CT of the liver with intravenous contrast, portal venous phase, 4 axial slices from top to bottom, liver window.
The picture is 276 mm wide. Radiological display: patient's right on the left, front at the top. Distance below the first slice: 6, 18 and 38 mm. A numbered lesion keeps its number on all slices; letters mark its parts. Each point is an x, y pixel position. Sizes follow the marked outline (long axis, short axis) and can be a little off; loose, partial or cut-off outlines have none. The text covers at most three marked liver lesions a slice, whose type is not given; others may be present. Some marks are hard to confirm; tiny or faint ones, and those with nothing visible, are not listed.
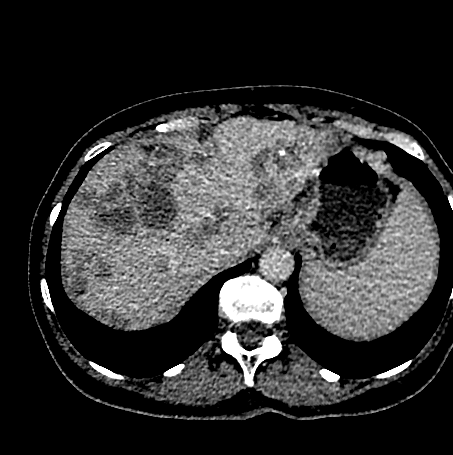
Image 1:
This slice shows at least four marked areas, which belong to at least two liver lesions. (1a) Lobulated hypoattenuating part mainly in the right lobe, 71 x 45 mm overall, at (142, 199). (1b) Hypoattenuating part in the right lobe, abutting the liver capsule, at (84, 269). (2) Lobulated hypoattenuating lesion, in the liver, at (263, 163). Part 1a measures about 55 HU against about 85 HU in the liver around it. It is partially enhancing, ranging from about 20 to 85 HU.
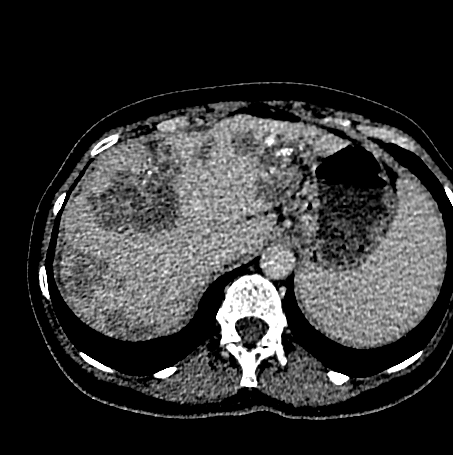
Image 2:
This slice shows five marked areas, which belong to four liver lesions. (1a) Hypoattenuating part mostly in the right hepatic lobe, 66 x 48 mm overall, at (143, 200). (2) Lobulated hypoattenuating mass, mainly in the left lobe, at (275, 181). (1b) Rounded hypoattenuating part, 32 x 31 mm, in the right liver lobe, at (86, 274). Part 1a's attenuation is about 50 HU; the adjacent liver is about 90 HU. It enhances only in part, measuring from about 25 to 85 HU.
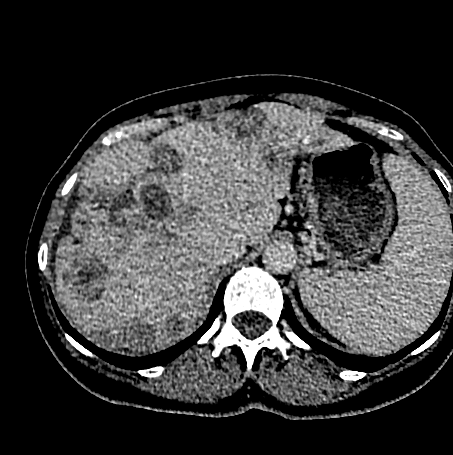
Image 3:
There are at least eight marked areas on this slice; they are parts of at least five liver lesions. (1a) Large hypoattenuating part, mostly in the right hepatic lobe, at (147, 207). (1b) Rounded hypoattenuating part, 29 x 27 mm, in the right lobe, at (86, 277). (2a) 28 x 26 mm hypoattenuating part in the left liver lobe, subcapsular, at (249, 128). Part 1a's attenuation is about 60 HU; the adjacent liver is about 90 HU. It enhances only in part, measuring from about 25 to 95 HU.
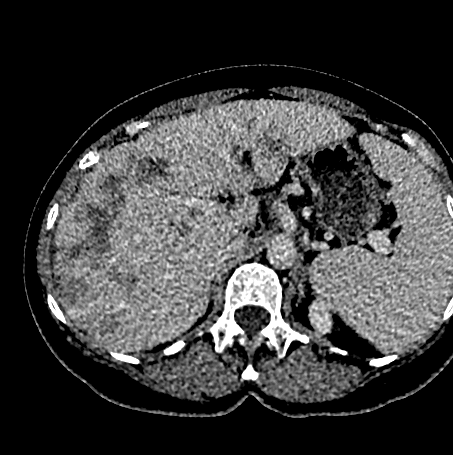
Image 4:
This slice shows at least five marked areas, which belong to at least four liver lesions. (1a) Hypoattenuating part, 87 x 31 mm overall, mostly in the right hepatic lobe, at (99, 217). (1b) Round hypoattenuating part, 21 x 18 mm, in the right hepatic lobe, at (67, 288). (3) Hypoattenuating lesion, 20 x 14 mm, in the left lobe, at (276, 146). Part 1a's attenuation is about 55 HU; the adjacent liver is about 90 HU. It enhances only in part, measuring from about 30 to 90 HU.
Conclusion: These slices show eight marked liver lesions in both lobes.